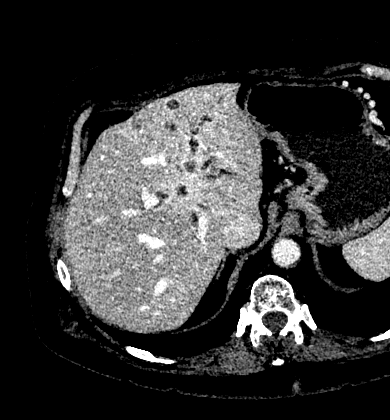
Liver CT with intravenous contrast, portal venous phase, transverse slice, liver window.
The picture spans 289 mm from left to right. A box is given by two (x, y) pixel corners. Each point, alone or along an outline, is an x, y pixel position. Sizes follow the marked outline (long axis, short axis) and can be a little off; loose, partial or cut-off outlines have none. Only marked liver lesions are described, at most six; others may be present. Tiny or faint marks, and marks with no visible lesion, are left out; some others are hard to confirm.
{"findings": "This slice shows four marked liver lesions. (1) Hypoattenuating lesion, 0.9 x 0.7 cm, in the liver, outline (172, 99) (178, 103) (178, 106) (175, 108) (170, 108) (167, 105) (167, 103). (2) Hypoattenuating lesion in the liver, at (191, 167). This slice passes near its lower end. (3) Hypoattenuating focal lesion, 0.7 cm, in the right lobe, within (178, 186)-(185, 194). (4) 0.7 cm hypoattenuating lesion in the liver, outline (169, 124) (173, 124) (175, 129) (170, 130) (167, 127) (167, 125). Lesions 1 and 4 are too small to characterize.", "impression": "Multiple liver lesions, up to 9 mm here. All are hypoattenuating to the liver."}